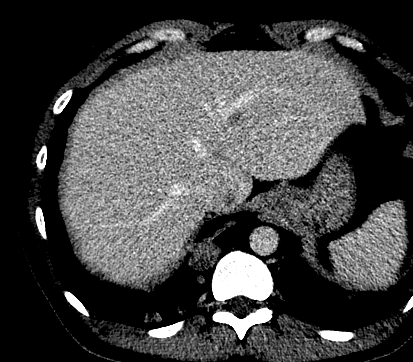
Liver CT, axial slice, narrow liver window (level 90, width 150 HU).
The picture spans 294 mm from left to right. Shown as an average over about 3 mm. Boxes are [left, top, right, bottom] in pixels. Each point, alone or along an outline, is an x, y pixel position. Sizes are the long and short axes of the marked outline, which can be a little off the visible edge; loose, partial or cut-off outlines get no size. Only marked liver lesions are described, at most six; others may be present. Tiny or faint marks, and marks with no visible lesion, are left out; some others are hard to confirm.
Hypoattenuating focal lesion in the liver, about 10 by 8 mm. Its attenuation is about 60 HU; the adjacent liver is about 95 HU. Its bounding box is [224, 193, 234, 205].